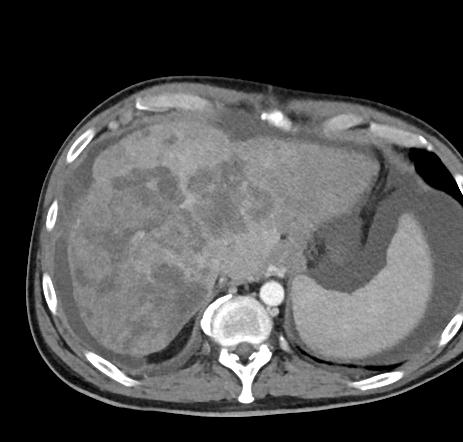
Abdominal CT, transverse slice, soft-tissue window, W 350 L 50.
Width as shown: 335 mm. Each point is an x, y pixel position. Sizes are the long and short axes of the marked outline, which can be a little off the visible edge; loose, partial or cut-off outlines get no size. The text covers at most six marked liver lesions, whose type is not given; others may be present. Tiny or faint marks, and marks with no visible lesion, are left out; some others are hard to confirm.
{"findings": "Three marked liver lesions are seen on this slice. (1) Large hypoattenuating lesion in the liver, at (227, 201). (2) Hypoattenuating focal lesion, 1.0 x 0.7 cm, in the liver, at (172, 139). (3) 0.6 cm hypoattenuating lesion in the liver, at (145, 132). At this size, lesion 3 is too small to characterize.", "appearance": "Lesion 1 is hypoattenuating to the liver parenchyma by about 25 HU (50 versus 75 HU). It could be a cluster of lesions or two adjacent lesions that have merged.", "impression": "Three liver lesions in both lobes on this slice. All are hypoattenuating to the liver."}